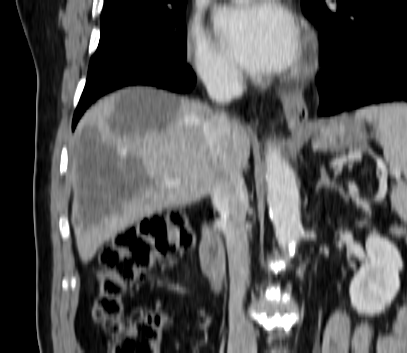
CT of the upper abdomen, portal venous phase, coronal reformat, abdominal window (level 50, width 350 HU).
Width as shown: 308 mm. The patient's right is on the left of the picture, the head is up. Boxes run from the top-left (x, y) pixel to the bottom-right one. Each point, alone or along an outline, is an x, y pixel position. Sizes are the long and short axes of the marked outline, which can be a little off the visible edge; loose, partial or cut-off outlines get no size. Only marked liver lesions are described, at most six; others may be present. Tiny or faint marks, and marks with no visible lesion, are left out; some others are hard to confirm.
One marked liver lesion appears as two separate parts on this plane. (1a) Large hypoattenuating part, in the right hepatic lobe, at (106, 182). (1b) 57 x 37 mm hypoattenuating part in the right hepatic lobe, subcapsular, outline 134,86 150,86 151,89 160,89 161,92 172,92 172,95 176,96 180,102 179,118 176,124 172,124 168,131 146,131 145,134 136,134 135,138 117,138 110,128 112,115 116,111 122,92 127,92. Part 1a's attenuation is about 30 HU; the adjacent liver is about 85 HU. It may consist of adjoining lesions.